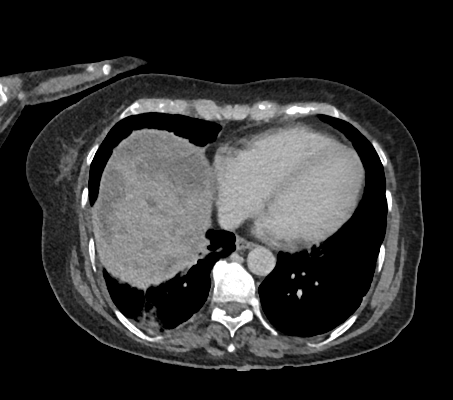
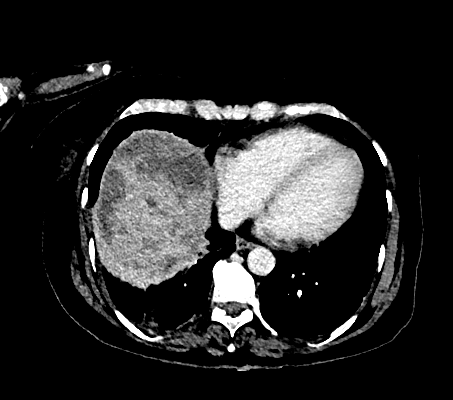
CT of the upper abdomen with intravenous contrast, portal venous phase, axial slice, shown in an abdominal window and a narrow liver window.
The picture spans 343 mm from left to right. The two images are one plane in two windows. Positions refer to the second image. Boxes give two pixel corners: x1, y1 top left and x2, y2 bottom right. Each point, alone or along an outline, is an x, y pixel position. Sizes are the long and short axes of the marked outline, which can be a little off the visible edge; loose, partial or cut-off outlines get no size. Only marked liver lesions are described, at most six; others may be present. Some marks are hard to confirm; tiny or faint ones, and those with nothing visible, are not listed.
On this image: One marked liver lesion appears as at least five separate parts on this slice. (1a) Lobulated poorly enhancing, hypoattenuating part, 71 x 44 mm overall, in the liver, subcapsular, within x1=117 y1=133 x2=207 y2=204. (1b) Hypoattenuating, poorly enhancing part in the right liver lobe, at (114, 184). (1c) Hypoattenuating part in the right liver lobe, at (151, 245). (1d) Faintly hypoattenuating part in the right hepatic lobe, at (172, 228). (1e) Hypoattenuating part, 8 x 6 mm, in the right liver lobe, within x1=147 y1=198 x2=156 y2=207. Part 1a's attenuation is about 45 HU; the adjacent liver is about 75 HU. It could be a cluster of lesions or two adjacent lesions that have merged.